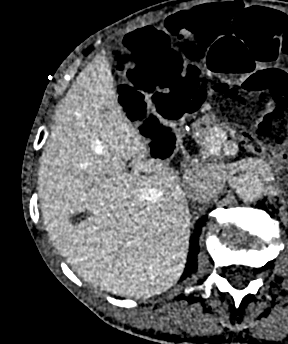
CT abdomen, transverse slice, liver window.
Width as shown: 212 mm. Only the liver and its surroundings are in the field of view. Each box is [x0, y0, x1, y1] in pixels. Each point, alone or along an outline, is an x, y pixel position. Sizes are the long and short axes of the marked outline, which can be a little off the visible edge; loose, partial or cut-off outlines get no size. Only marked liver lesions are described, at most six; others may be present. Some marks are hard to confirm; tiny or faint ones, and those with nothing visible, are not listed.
Findings: Ovoid hypoattenuating lesion in the right hepatic lobe, about 16 by 8 mm. It is hypoattenuating to the liver parenchyma by about 65 HU (40 versus 105 HU). It is well defined. Its bounding box is [69, 211, 89, 224].
Summary: Ovoid hypoattenuating lesion, 1.6 cm, in the right hepatic lobe.